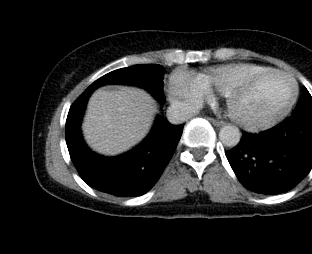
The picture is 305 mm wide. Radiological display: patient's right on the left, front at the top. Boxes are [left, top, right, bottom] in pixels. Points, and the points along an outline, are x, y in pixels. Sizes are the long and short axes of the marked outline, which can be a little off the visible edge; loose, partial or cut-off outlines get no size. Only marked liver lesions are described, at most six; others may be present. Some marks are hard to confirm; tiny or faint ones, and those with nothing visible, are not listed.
CT of the liver with intravenous contrast, portal venous phase, transverse slice, abdominal window (level 60, width 360 HU).
Description: This slice shows a hypoattenuating lesion in the right liver lobe, anteriorly. This slice passes near its upper end. Position: (111, 87).
Impression: Hypoattenuating lesion in the right liver lobe.